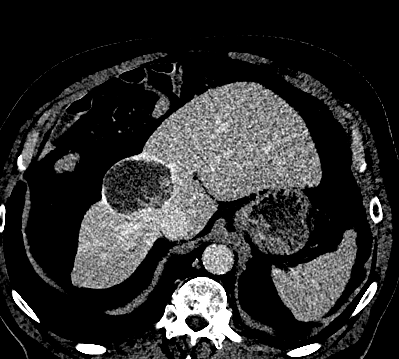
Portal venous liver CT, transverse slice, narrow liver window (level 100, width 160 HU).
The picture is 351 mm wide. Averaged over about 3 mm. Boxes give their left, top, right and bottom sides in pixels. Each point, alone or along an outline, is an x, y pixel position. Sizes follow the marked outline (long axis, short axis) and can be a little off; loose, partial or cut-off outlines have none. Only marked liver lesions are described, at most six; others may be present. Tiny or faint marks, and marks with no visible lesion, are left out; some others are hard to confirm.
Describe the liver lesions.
A hypoattenuating, poorly enhancing mass is seen in the liver, subcapsular; it measures about 61 by 47 mm on this slice.
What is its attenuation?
Its attenuation is about 50 HU; the adjacent liver is about 120 HU. Its margin is well defined.
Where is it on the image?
Its outline runs through (128, 160) (136, 161) (142, 160) (146, 162) (155, 162) (164, 166) (169, 170) (170, 193) (168, 198) (162, 203) (160, 207) (155, 208) (147, 206) (133, 212) (119, 212) (114, 209) (107, 201) (104, 191) (104, 182) (107, 173) (114, 166).